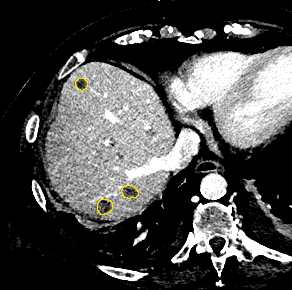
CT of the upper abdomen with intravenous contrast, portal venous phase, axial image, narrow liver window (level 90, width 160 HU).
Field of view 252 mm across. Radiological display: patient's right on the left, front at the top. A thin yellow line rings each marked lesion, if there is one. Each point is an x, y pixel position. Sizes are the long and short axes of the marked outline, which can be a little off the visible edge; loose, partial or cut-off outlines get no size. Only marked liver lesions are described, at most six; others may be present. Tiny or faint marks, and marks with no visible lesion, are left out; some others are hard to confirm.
Findings: This slice shows three marked liver lesions. (1) Round hypoattenuating, poorly enhancing lesion, 1.3 x 1.2 cm, in the right liver lobe, posteriorly, at (104, 206). (2) 1.4 x 1.0 cm ovoid hypoattenuating, poorly enhancing lesion in the right liver lobe, at (129, 191). (3) Hypoattenuating lesion, 1.0 x 0.9 cm, in the right liver lobe, anteriorly, at (81, 83). Lesion 1 measures about 50 HU against about 105 HU in the liver around it. It is well defined.
IMPRESSION: Multiple liver lesions in the right lobe, up to 1.4 cm here. All are hypoattenuating to the liver.